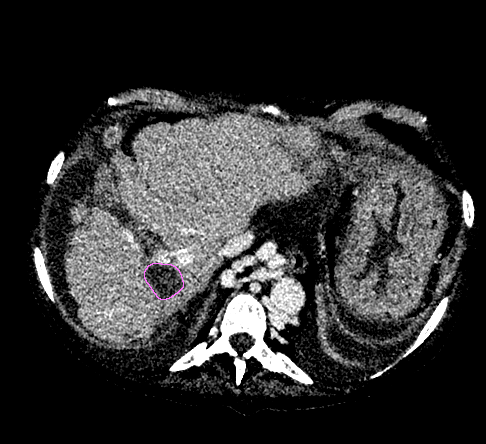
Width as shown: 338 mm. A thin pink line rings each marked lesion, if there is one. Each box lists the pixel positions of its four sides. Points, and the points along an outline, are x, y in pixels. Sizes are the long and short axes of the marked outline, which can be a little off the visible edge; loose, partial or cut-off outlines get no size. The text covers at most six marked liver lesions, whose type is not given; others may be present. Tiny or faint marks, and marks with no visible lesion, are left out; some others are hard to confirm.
Portal venous CT of the liver, transverse slice, liver window, W 150 L 90.
This slice shows a round hypoattenuating focal lesion in the right liver lobe, about 2.8 x 2.4 cm. Its attenuation is about 40 HU; the adjacent liver is about 100 HU. It is well defined.